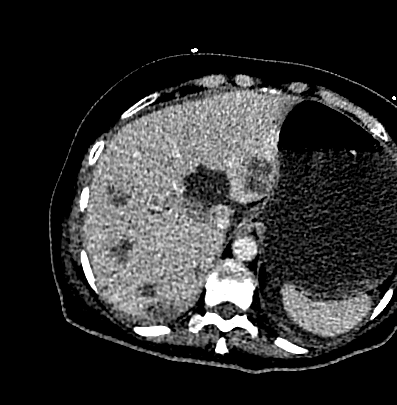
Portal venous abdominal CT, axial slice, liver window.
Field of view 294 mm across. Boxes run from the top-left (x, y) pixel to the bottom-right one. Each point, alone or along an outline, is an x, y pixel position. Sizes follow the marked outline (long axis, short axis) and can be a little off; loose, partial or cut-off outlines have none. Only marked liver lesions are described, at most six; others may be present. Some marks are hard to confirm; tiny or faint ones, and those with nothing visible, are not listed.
Findings: Six focal liver lesions are marked on this slice. (1) 42 by 34 mm hypoattenuating mass in the liver, within (183, 165) to (228, 220). (2) Poorly enhancing, hypoattenuating lesion, 29 by 22 mm, mainly in the left lobe, within (244, 157) to (272, 194). (3) Hypoattenuating, poorly enhancing focal lesion in the right hepatic lobe, at (118, 196). (4) 18 by 14 mm ovoid hypoattenuating, poorly enhancing lesion in the right liver lobe, within (111, 239) to (131, 262). (5) Poorly enhancing, hypoattenuating focal lesion, in the right lobe, posteriorly, at (156, 311). (6) Hypoattenuating lesion, 13 by 10 mm, in the right lobe, toward the back, within (139, 284) to (155, 297). Lesion 1 is hypoattenuating to the liver parenchyma by about 70 HU (25 versus 95 HU). It is partially enhancing, ranging from about 0 to 70 HU. It is well circumscribed.
IMPRESSION: Multiple liver lesions in both lobes, up to 4.2 cm here. All are hypoattenuating to the liver.